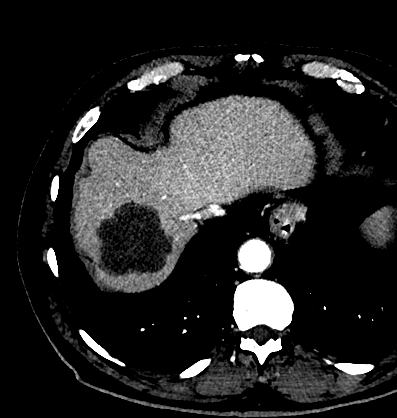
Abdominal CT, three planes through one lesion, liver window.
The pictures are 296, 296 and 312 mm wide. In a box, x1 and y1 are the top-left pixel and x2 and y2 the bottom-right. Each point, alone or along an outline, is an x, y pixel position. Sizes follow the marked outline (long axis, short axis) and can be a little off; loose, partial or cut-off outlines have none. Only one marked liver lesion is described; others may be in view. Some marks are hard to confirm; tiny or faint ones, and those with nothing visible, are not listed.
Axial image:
Round hypoattenuating mass in the right lobe, about 60 by 56 mm. Its attenuation is about 25 HU; the adjacent liver is about 90 HU. It is well defined. Location on the image: x1=97 y1=202 x2=171 y2=275.
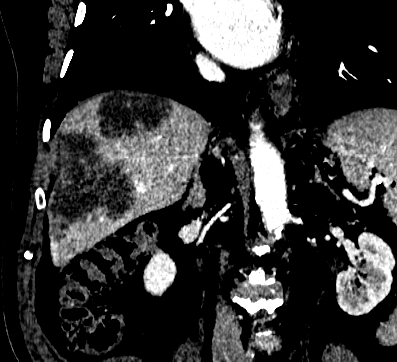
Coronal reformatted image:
56 by 38 mm. Its bounding box is x1=98 y1=88 x2=170 y2=138.
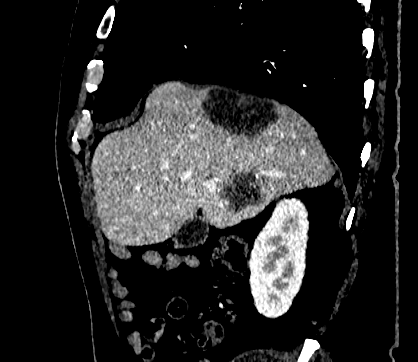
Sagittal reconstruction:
57 by 35 mm. Position: x1=203 y1=87 x2=277 y2=137.
Conclusion: The lesion has a longest axial diameter of 61 mm over all slices, spans 40 mm from top to bottom and holds about 60 mL.